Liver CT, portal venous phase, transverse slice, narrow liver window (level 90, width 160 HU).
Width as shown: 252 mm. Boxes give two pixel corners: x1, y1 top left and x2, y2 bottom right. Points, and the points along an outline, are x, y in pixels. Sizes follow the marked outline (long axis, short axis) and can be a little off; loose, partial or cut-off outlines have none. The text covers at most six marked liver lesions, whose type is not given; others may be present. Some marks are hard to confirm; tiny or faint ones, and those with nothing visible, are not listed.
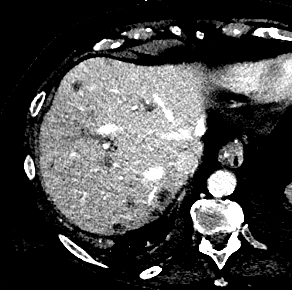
Findings: This slice shows at least six marked liver lesions. (1) Rounded poorly enhancing, hypoattenuating focal lesion, 15 x 14 mm, in the right hepatic lobe, posteriorly, within x1=156 y1=189 x2=171 y2=205. (2) Oval hypoattenuating lesion, 10 x 8 mm, in the right hepatic lobe, posteriorly, within x1=113 y1=223 x2=124 y2=231. (3) Hypoattenuating lesion, in the right liver lobe, posteriorly, at (130, 204). (4) 9 mm hypoattenuating lesion in the right lobe, toward the front, within x1=72 y1=81 x2=81 y2=91. (5) Hypoattenuating lesion, 10 x 7 mm, in the right hepatic lobe, toward the back, subcapsular, within x1=150 y1=209 x2=160 y2=217. (6) 9 x 7 mm hypoattenuating lesion in the right hepatic lobe, within x1=103 y1=157 x2=111 y2=167. Lesion 1 measures about 45 HU against about 110 HU in the liver around it.
Summary: Multiple liver lesions in the right lobe. All are hypoattenuating to the liver.